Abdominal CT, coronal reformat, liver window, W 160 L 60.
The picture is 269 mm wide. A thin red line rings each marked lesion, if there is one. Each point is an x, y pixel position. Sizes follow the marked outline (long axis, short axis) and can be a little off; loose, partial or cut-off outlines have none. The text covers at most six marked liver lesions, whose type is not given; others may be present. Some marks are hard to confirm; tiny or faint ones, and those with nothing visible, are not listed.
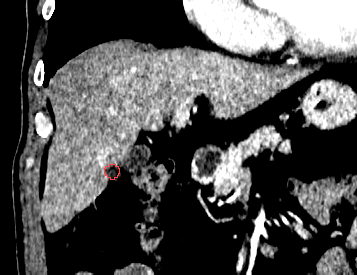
Description: Hypoattenuating focal lesion in the right lobe, subcapsular, about 11 by 10 mm. Its attenuation is about 5 HU; the adjacent liver is about 75 HU. It is well circumscribed.
Conclusion: Hypoattenuating focal lesion in the right lobe, 1.1 cm on this plane.